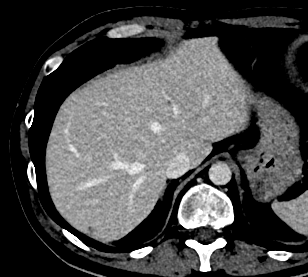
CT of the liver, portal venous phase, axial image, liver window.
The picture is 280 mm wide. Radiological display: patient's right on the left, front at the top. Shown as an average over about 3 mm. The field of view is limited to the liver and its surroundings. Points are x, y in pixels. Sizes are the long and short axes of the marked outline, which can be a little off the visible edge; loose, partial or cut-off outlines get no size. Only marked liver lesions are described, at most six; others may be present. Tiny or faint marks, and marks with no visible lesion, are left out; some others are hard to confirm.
There is a hypoattenuating lesion in the right hepatic lobe, posteriorly, measuring about 4 mm. It is too small to characterize. Location on the image: (90, 229).